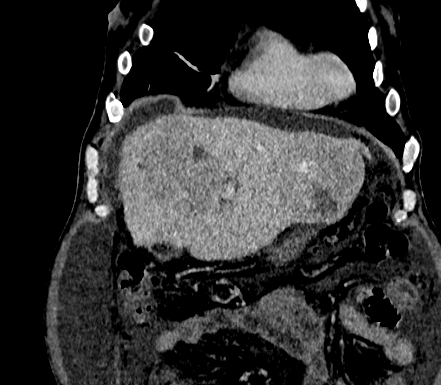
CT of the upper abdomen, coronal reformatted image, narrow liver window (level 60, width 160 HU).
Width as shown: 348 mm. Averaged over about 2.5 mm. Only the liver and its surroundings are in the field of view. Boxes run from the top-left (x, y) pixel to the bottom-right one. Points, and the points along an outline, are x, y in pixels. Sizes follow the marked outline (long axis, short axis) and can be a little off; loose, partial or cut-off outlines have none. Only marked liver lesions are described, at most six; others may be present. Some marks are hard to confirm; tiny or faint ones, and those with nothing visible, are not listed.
Findings: This plane shows a hypoattenuating lesion in the left liver lobe. It is hypoattenuating to the liver parenchyma by about 30 HU (35 versus 65 HU). It lies at (321, 203).
Impression: Hypoattenuating lesion in the left liver lobe.